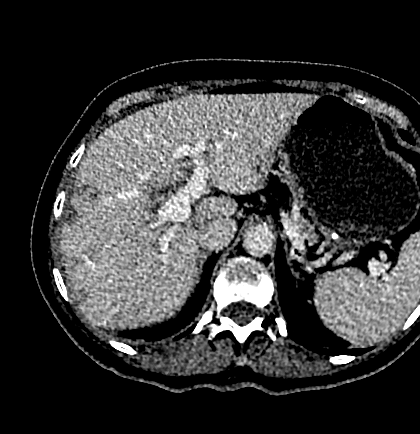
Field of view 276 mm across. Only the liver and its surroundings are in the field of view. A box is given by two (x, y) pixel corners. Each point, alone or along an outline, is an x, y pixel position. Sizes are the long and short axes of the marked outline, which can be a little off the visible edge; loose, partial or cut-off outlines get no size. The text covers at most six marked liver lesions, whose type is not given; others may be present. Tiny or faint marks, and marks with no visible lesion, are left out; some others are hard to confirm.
Liver CT with intravenous contrast, portal venous phase, transverse slice, narrow liver window (level 90, width 180 HU).
This slice shows a hypoattenuating lesion in the liver, subcapsular. This slice passes near its lower end. Its attenuation is about 80 HU; the adjacent liver is about 105 HU. It lies at (262, 168).